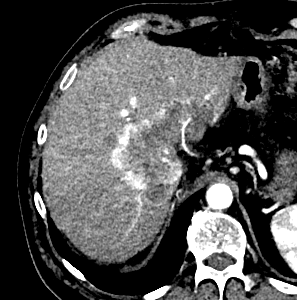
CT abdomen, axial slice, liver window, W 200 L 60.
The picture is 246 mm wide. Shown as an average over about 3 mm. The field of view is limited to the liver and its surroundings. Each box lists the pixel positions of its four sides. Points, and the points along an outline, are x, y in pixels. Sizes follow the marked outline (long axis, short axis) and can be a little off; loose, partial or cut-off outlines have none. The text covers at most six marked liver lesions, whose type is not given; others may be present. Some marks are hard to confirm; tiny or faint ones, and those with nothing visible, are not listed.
- Findings: This slice shows a large hypoattenuating lesion in the liver.
- Appearance: Its attenuation is about 60 HU; the adjacent liver is about 80 HU. It is heterogeneous, ranging from about 30 to 95 HU. Its outline is notched, as when neighboring lesions touch.
- Position: (180, 124).
- Impression: Large hypoattenuating lesion in the liver on this slice.